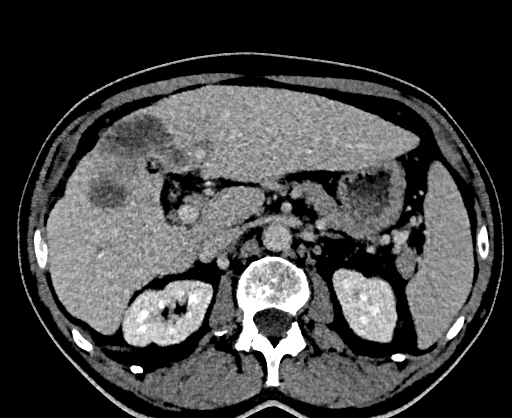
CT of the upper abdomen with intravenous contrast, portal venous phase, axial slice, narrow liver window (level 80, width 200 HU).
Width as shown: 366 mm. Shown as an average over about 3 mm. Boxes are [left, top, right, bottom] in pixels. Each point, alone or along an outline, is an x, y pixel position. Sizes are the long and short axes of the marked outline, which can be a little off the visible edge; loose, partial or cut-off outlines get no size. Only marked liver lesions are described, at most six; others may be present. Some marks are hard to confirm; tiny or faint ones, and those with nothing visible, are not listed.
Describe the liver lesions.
A large hypoattenuating, poorly enhancing lesion is seen mostly in the right hepatic lobe. It is larger on the slices above.
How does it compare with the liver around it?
It measures about 50 HU against about 95 HU in the liver around it. It could be a cluster of lesions or two adjacent lesions that have merged.
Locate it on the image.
Position: (127, 143).